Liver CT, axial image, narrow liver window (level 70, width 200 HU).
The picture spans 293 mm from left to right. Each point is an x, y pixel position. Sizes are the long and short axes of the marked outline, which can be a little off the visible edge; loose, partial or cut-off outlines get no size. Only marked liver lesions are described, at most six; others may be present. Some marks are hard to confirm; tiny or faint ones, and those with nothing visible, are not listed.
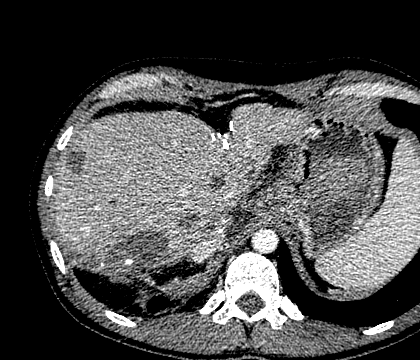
Five marked liver lesions are seen on this slice. (1) 43 by 24 mm ovoid hypoattenuating mass lesion in the right hepatic lobe, posteriorly, at (144, 249). (2) 17 by 14 mm hypoattenuating lesion in the right hepatic lobe, at (75, 160). (3) Ovoid hypoattenuating focal lesion, 13 by 8 mm, in the right lobe, at (189, 220). (4) Hypoattenuating focal lesion, 11 by 10 mm, in the liver, at (217, 182). (5) 4 mm hypoattenuating focal lesion in the right lobe, at (113, 202). At this size, lesion 5 is too small to characterize. Lesion 1 is hypoattenuating to the liver parenchyma by about 35 HU (50 versus 85 HU).